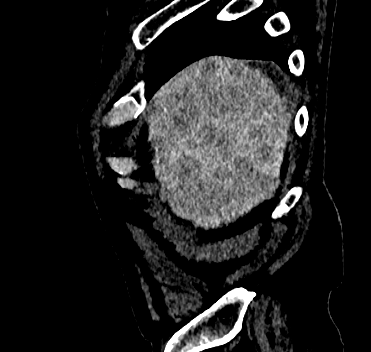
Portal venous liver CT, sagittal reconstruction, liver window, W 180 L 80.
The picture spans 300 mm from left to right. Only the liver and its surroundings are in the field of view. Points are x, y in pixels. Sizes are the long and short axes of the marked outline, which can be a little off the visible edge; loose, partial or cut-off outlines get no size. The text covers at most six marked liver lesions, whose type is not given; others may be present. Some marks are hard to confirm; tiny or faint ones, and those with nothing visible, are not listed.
This plane shows at least seven marked areas that join into one lesion outside it. (1a) Large faintly hypoattenuating part, in the right lobe, at (206, 197). (1b) Heterogeneously enhancing part in the right hepatic lobe, at (222, 99). (1c) 26 by 17 mm hypoattenuating part in the right lobe, at (182, 122). (1d) 17 by 14 mm round hypoattenuating part in the right hepatic lobe, posteriorly, at (259, 133). (1e) 17 by 12 mm ovoid mildly hypoattenuating part in the right lobe, at (210, 69). (1f) Round hypoattenuating part, 14 by 12 mm, in the right liver lobe, posteriorly, at (266, 154). Part 1a measures about 70 HU against about 85 HU in the liver around it. It may consist of adjoining lesions.